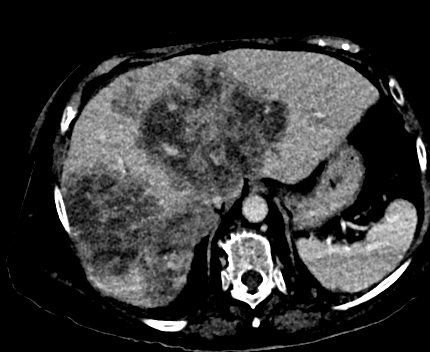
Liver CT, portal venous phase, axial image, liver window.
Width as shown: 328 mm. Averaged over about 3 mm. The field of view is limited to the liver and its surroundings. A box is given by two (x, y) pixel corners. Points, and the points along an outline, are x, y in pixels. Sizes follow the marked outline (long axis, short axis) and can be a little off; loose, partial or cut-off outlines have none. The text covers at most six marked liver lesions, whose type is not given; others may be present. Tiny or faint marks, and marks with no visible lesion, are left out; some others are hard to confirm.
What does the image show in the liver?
This slice shows at least two marked areas that join into one lesion outside it. (1a) Lobulated hypoattenuating part in the liver, 135 x 99 mm overall, within (112, 61)-(288, 196). (1b) Hypoattenuating part, 123 x 94 mm overall, in the right liver lobe, within (64, 165)-(215, 304).
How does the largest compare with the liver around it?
Part 1a's attenuation is about 60 HU; the adjacent liver is about 110 HU. It is partially enhancing, ranging from about 35 to 95 HU. It may consist of adjoining lesions.